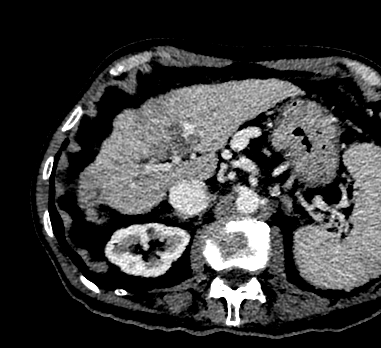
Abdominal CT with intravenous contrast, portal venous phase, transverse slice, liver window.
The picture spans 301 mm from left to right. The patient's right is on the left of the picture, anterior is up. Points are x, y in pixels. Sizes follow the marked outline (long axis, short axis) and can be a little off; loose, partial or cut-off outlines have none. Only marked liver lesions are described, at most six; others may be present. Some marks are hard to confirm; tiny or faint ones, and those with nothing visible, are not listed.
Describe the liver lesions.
This slice shows a hypoattenuating mass lesion in the liver.
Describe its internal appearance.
It is hypoattenuating to the liver parenchyma by about 20 HU (75 versus 95 HU).
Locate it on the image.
It lies at (160, 142).